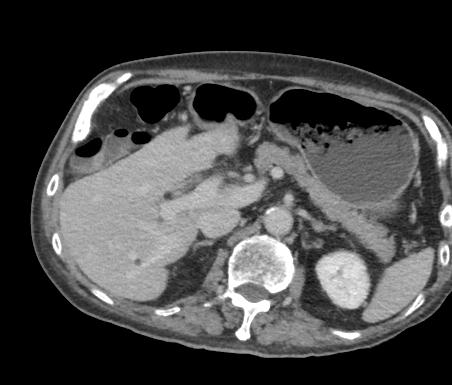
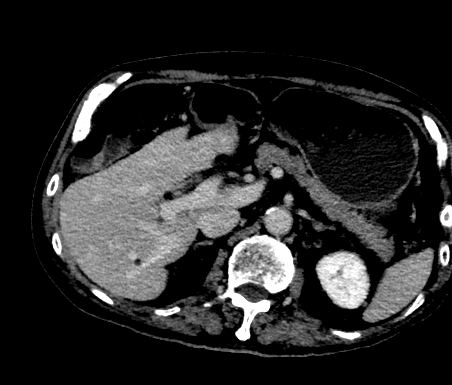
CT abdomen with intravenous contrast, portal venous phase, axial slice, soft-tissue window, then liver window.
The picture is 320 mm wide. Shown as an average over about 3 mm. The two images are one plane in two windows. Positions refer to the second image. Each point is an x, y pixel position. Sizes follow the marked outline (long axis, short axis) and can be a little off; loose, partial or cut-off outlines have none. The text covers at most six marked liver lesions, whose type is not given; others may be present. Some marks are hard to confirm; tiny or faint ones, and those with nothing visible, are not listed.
A hypoattenuating lesion is seen in the right lobe, posteriorly; it measures about 5 mm on this slice. At this size it is too small to characterize. It lies at (138, 261).